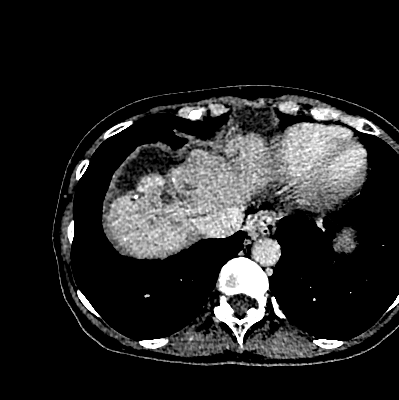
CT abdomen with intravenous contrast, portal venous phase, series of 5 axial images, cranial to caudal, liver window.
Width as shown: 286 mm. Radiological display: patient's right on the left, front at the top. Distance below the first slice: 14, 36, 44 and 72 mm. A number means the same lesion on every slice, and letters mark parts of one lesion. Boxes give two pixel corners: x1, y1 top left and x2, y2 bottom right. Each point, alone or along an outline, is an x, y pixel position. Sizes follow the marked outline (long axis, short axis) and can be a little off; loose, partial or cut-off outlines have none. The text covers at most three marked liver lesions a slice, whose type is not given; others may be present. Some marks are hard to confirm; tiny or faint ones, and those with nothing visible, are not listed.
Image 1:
(1) Lesion with heterogeneous contrast enhancement in the liver. It is larger on the slices below. It enhances only in part, measuring from about 35 to 100 HU. It lies at (170, 192).
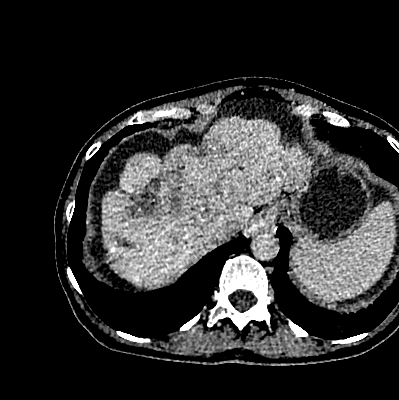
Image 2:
This slice shows at least two marked liver lesions. (1) Hypoattenuating mass mostly in the right hepatic lobe, at (157, 191). (2) Poorly enhancing, hypoattenuating focal lesion, in the liver, at (201, 148). Lesion 1 measures about 70 HU against about 90 HU in the liver around it. It enhances only in part, measuring from about 35 to 105 HU.
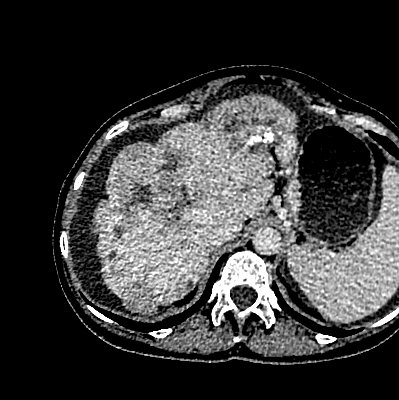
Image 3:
At least two marked liver lesions are seen on this slice. (1) Large mildly hypoattenuating mass mainly in the right lobe, at (164, 193). (3) Hypoattenuating lesion, in the left liver lobe, at (232, 127). Lesion 1's attenuation is about 75 HU; the adjacent liver is about 90 HU. It enhances only in part, measuring from about 35 to 100 HU.
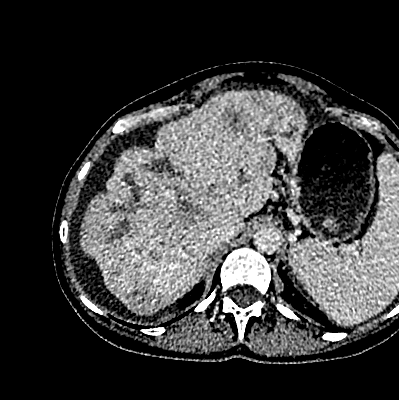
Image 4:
This slice shows at least three marked areas, which belong to at least two liver lesions. (1a) Large hypoattenuating part mostly in the right hepatic lobe, at (154, 172). (3) Hypoattenuating lesion in the left hepatic lobe, at (233, 123). (1b) Hypoattenuating part, in the liver, at (182, 203). Part 1a's attenuation is about 60 HU; the adjacent liver is about 90 HU. It is partially enhancing, ranging from about 30 to 100 HU.
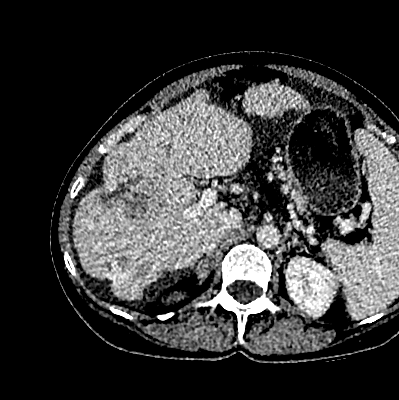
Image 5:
(1) There is a hypoattenuating mass lesion in the right liver lobe. It is hypoattenuating to the liver parenchyma by about 20 HU (70 versus 90 HU). It lies at (138, 202).
IMPRESSION: These slices show three marked liver lesions in both lobes.